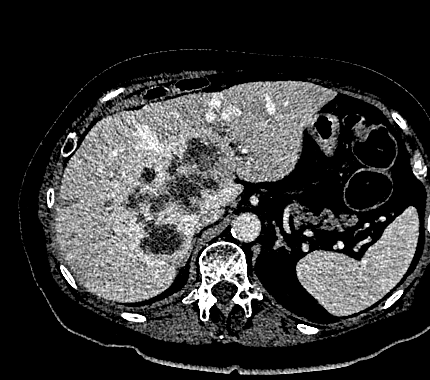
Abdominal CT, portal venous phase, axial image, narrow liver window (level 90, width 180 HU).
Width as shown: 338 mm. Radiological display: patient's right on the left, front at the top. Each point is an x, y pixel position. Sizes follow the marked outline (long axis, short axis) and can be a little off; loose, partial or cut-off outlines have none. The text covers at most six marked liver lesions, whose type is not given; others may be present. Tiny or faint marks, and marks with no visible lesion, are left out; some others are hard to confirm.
Findings: This slice shows two marked liver lesions. (1) Large lobulated hypoattenuating mass lesion in the liver, at (165, 213). (2) Hypoattenuating lesion, in the right liver lobe, at (67, 202). This slice passes near its upper end. Lesion 1 is hypoattenuating to the liver parenchyma by about 50 HU (65 versus 115 HU). It enhances only in part, measuring from about 20 to 135 HU. It could be a cluster of lesions or two adjacent lesions that have merged.
Impression: Two liver lesions in both lobes on this slice.